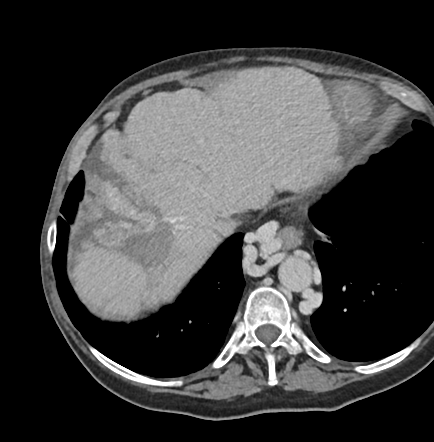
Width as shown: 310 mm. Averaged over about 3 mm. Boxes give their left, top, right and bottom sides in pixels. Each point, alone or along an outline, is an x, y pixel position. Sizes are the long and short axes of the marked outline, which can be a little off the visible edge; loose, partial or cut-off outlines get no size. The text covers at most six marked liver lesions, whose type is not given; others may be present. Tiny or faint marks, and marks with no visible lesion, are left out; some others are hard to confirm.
CT of the liver, portal venous phase, transverse slice, soft-tissue window, W 400 L 40.
This slice shows a hypoattenuating lesion in the right lobe. Position: (150, 245).